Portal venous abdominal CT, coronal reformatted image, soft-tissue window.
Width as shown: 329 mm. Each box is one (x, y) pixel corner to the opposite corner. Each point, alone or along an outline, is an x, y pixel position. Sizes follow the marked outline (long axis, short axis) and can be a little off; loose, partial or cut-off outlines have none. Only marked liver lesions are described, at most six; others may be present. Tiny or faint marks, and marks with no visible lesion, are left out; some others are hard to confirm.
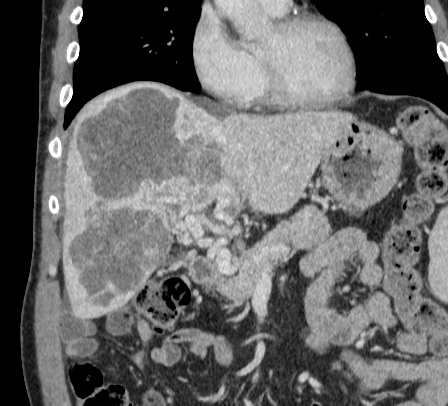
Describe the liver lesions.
One marked liver lesion appears as at least two separate parts on this plane. (1a) Hypoattenuating part mainly in the right lobe, 112 by 86 mm overall, within (77, 89) to (222, 202). (1b) 80 by 59 mm oval hypoattenuating part in the right liver lobe, within (69, 207) to (169, 305).
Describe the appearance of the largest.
Part 1a measures about 30 HU against about 120 HU in the liver around it. It enhances only in part, measuring from about 10 to 80 HU. It could be a cluster of lesions or two adjacent lesions that have merged.